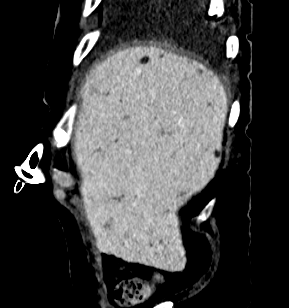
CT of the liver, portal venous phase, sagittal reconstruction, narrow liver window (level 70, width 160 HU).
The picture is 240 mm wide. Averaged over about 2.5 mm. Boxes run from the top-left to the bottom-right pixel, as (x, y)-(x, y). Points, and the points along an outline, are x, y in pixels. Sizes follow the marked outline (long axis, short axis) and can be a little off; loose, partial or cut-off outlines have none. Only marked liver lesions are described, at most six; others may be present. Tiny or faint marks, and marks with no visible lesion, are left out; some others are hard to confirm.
FINDINGS: This plane shows at least two marked liver lesions. (1) Hypoattenuating lesion, 9 x 6 mm, in the right liver lobe, within (140, 55)-(149, 64). (2) 5 mm hypoattenuating focal lesion in the right lobe, toward the back, within (214, 151)-(218, 156). Both are too small to characterize.
Conclusion: Multiple liver lesions in the right lobe, up to 9 mm here.